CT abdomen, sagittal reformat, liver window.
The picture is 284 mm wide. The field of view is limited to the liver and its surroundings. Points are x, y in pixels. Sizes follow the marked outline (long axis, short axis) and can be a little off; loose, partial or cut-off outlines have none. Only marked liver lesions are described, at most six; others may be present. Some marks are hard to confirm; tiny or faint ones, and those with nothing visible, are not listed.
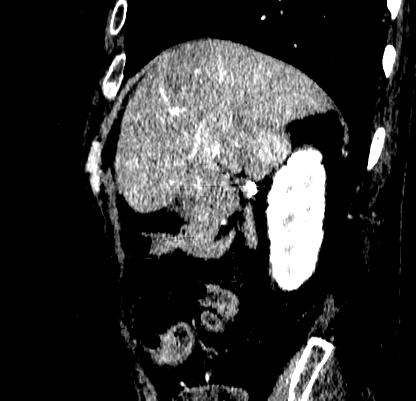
Description: This plane shows a round hyperattenuating lesion in the right lobe, posteriorly, about 25 x 21 mm. It measures about 90 HU against about 55 HU in the liver around it.
Summary: Round hyperattenuating lesion, 2.5 cm, in the right lobe.